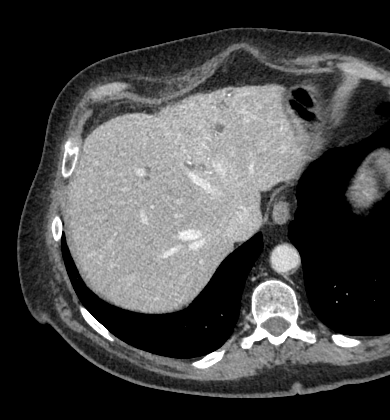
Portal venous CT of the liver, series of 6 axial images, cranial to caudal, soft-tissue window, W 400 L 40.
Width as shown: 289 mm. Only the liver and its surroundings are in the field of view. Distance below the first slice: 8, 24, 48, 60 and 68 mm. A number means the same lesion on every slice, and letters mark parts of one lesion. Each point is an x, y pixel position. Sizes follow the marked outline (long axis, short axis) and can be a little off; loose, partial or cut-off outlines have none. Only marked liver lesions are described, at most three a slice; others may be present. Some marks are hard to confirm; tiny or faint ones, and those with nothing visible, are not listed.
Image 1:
(1) A hypoattenuating focal lesion is seen in the liver; it measures about 6 mm on this slice. Position: (219, 128).
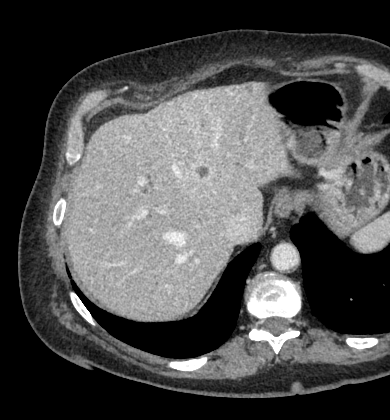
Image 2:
(2) This slice shows a hypoattenuating lesion in the liver. This slice passes near its upper end. It lies at (202, 171).
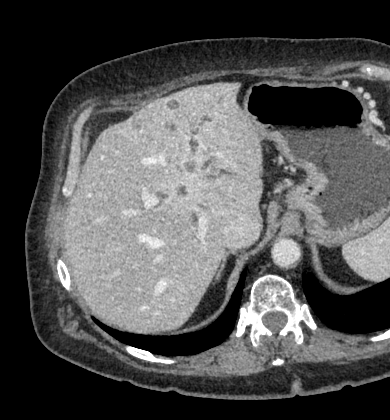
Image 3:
Four focal liver lesions are marked on this slice. (3) 9 by 7 mm hypoattenuating lesion in the liver, at (172, 104). (2) Hypoattenuating lesion, in the liver, at (191, 167). This slice passes near its lower end. (4) Hypoattenuating focal lesion, 7 mm, in the right liver lobe, at (181, 190). Lesion 3 is too small to characterize.
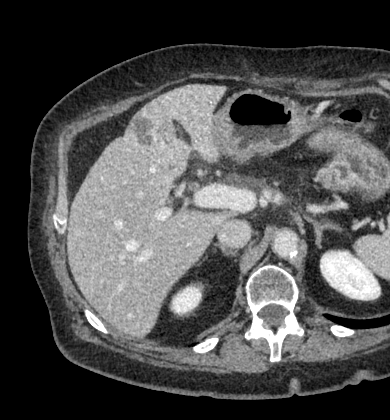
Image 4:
(5) This slice shows an ovoid hypoattenuating, poorly enhancing lesion in the right hepatic lobe, anteriorly, about 22 by 15 mm. It is hypoattenuating to the liver parenchyma by about 65 HU (50 versus 115 HU). It is well circumscribed.
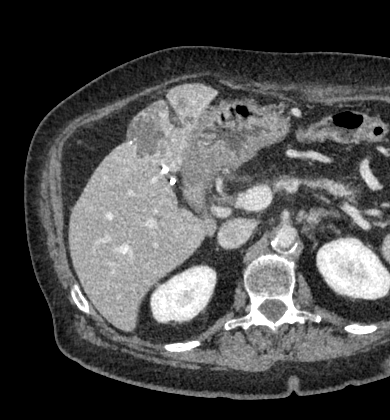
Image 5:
Two marked liver lesions are seen on this slice. (5) 31 by 27 mm poorly enhancing, hypoattenuating lesion mostly in the right hepatic lobe, abutting the liver capsule, at (147, 134). (6) Slightly hypoattenuating lesion, in the liver, at (176, 98). Lesion 5's attenuation is about 50 HU; the adjacent liver is about 115 HU.
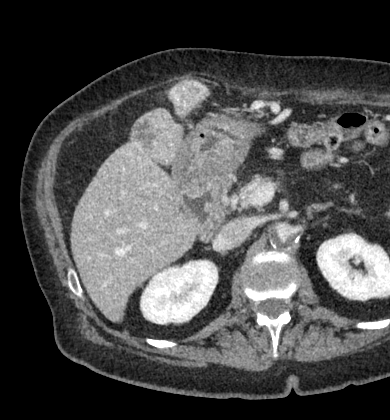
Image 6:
(5) Poorly enhancing, hypoattenuating lesion in the right lobe, toward the front, subcapsular, about 22 by 18 mm. It measures about 60 HU against about 120 HU in the liver around it.
IMPRESSION: Seven marked liver lesions are seen on these slices. The largest spans 27 mm transverse, 31 mm anteroposterior and 27 mm craniocaudal, volume about 10 mL.